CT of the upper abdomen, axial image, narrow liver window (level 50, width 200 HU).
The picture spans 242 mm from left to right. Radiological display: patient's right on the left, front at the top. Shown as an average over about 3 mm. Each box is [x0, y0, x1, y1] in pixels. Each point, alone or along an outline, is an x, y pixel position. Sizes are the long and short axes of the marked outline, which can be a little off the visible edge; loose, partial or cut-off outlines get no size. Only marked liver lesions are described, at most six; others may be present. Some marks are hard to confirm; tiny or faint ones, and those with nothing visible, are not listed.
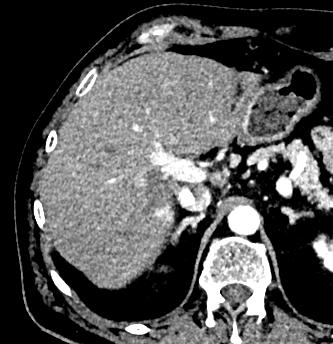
Findings: This slice shows a hypoattenuating lesion mostly in the right hepatic lobe. This slice passes near its lower end. Its attenuation is about 50 HU; the adjacent liver is about 70 HU. It lies at (156, 185).
Conclusion: Hypoattenuating lesion mostly in the right hepatic lobe on this slice.